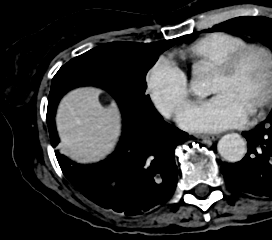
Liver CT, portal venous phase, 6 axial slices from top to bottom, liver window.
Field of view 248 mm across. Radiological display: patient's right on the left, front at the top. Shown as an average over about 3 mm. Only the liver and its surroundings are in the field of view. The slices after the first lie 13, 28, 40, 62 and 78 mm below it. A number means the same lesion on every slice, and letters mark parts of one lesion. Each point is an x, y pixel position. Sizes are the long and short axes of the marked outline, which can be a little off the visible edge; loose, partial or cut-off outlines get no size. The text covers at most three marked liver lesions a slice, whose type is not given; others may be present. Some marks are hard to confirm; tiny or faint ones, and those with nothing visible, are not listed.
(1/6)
(1) This slice shows a hypoattenuating lesion in the right hepatic lobe, about 15 by 12 mm. Its attenuation is about 10 HU; the adjacent liver is about 110 HU. Its margin is well defined.
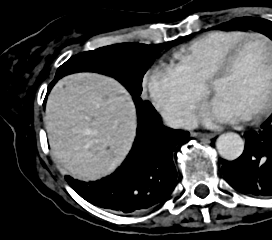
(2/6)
Two focal liver lesions are marked on this slice. (2) 4 mm hypoattenuating lesion in the right hepatic lobe, at (63, 85). (3) Hypoattenuating lesion, in the right hepatic lobe, at (108, 147). This slice passes near its upper end. At this size, lesion 2 is too small to characterize.
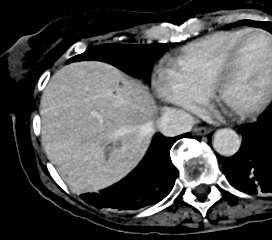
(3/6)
This slice shows three marked liver lesions. (3) Hypoattenuating lesion, 20 by 12 mm, in the right liver lobe, at (107, 147). (4) 5 mm hypoattenuating lesion in the right liver lobe, toward the front, at (120, 83). (5) Hypoattenuating focal lesion, 3 mm, in the right hepatic lobe, at (114, 92). Lesions 4 and 5 are too small to characterize. Lesion 3 is hypoattenuating to the liver parenchyma by about 30 HU (85 versus 115 HU).
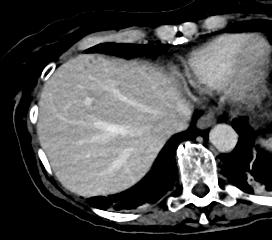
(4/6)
At least two marked liver lesions are seen on this slice. (6) 4 mm hypoattenuating lesion in the right lobe, toward the front, at (90, 61). (7) Hypoattenuating lesion, 3 mm, in the right lobe, toward the front, at (95, 58). At this size, both are too small to characterize.
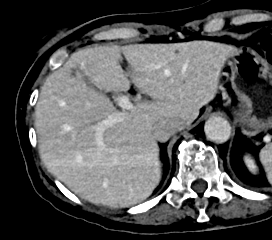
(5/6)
(8) Hypoattenuating lesion in the left lobe, about 5 mm. At this size it is too small to characterize. It lies at (176, 51).
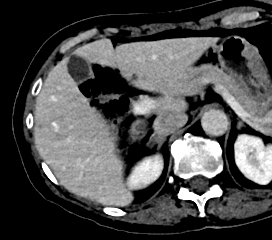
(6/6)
(9) A hypoattenuating focal lesion is seen in the liver; it measures about 4 mm on this slice. It is too small to characterize. It lies at (134, 75).
Conclusion: The scan holds more than 15 marked liver lesions in both lobes.